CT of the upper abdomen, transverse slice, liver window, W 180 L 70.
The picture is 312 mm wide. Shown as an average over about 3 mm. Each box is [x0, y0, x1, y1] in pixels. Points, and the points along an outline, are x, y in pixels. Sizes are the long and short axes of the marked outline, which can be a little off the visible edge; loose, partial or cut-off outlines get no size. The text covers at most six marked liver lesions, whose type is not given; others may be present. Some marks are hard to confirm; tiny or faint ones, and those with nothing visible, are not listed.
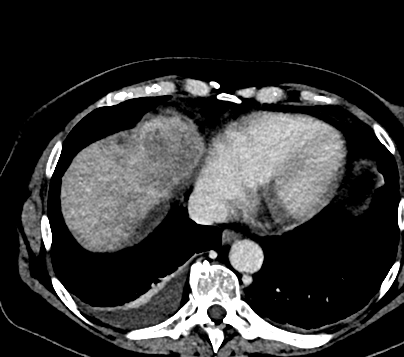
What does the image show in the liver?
Hypoattenuating lesion in the liver. This slice passes near its upper end.
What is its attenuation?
It is hypoattenuating to the liver parenchyma by about 20 HU (60 versus 80 HU).
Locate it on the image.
Location on the image: (173, 154).